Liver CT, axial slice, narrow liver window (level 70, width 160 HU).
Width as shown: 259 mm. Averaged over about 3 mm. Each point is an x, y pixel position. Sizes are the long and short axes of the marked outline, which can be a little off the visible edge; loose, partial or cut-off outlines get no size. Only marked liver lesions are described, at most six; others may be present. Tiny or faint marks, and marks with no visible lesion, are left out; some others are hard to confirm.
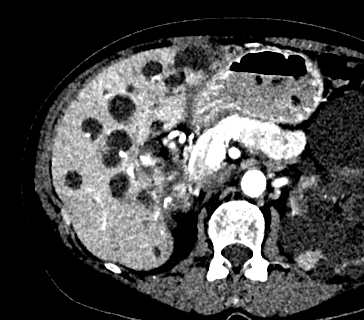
There are nine marked areas on this slice; they are parts of five liver lesions. (1) Large hypoattenuating lesion, in the liver, at (197, 59). (2a) Hypoattenuating part in the right liver lobe, at (117, 142). It is larger on the slices above. (2b) Hypoattenuating part in the right lobe, toward the front, at (121, 108). It is larger on the slices above. (3) Hypoattenuating lesion, 1.9 x 1.5 cm, in the right liver lobe, at (119, 184). (2c) Hypoattenuating part in the right lobe, at (92, 127). This slice passes near its lower end. (4) 1.3 x 1.3 cm round hypoattenuating lesion in the right liver lobe, at (73, 180). Lesion 1 is hypoattenuating to the liver parenchyma by about 80 HU (20 versus 100 HU). Its attenuation is heterogeneous, from about 0 to 85 HU. Its outline is notched, as when neighboring lesions touch.